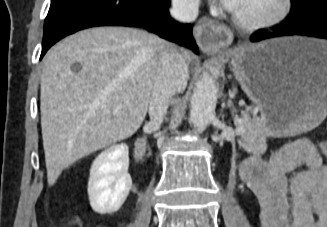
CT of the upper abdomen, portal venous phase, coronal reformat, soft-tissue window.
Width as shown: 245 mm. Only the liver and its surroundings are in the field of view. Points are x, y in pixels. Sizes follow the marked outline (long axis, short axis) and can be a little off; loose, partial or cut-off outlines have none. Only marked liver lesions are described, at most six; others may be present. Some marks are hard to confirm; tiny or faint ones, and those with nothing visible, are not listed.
This plane shows a rounded hypoattenuating lesion in the right liver lobe, about 1.0 x 0.9 cm. Its attenuation is about 25 HU; the adjacent liver is about 100 HU. Its margin is well defined. It lies at (76, 67).